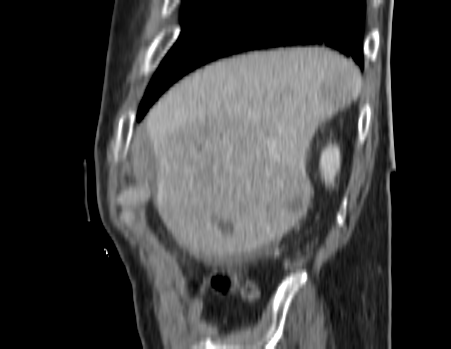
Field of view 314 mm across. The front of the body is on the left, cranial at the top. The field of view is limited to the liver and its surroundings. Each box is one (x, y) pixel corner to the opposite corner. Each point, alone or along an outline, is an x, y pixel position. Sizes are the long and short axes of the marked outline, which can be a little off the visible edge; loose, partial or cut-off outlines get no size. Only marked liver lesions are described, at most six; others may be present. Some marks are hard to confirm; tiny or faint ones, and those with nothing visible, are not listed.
Portal venous liver CT, sagittal reformat, soft-tissue window.
FINDINGS: This plane shows at least two marked liver lesions. (1) Large hypoattenuating lesion in the right lobe, subcapsular, at (222, 193). (2) Round hypoattenuating lesion, 2.7 x 2.4 cm, in the right lobe, toward the back, outline 328,72 344,72 346,78 349,79 352,90 350,100 346,100 345,103 342,103 341,107 329,107 328,103 324,103 323,100 320,100 319,86 322,82 322,79 325,79 328,75. Lesion 1's attenuation is about 80 HU; the adjacent liver is about 105 HU.
Conclusion: Multiple liver lesions in the right lobe.